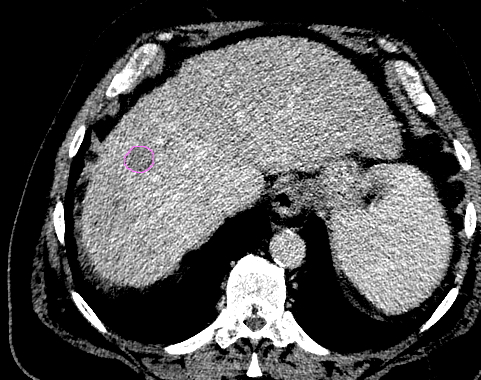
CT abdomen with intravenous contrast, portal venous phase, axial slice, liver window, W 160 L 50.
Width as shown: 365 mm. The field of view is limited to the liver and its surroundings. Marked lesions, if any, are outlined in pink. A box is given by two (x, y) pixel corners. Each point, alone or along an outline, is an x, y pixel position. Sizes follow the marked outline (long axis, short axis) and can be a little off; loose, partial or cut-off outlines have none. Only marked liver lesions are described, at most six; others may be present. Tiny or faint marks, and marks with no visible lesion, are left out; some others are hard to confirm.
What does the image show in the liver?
There is a rounded hypoattenuating lesion mainly in the right lobe, measuring about 22 x 19 mm.
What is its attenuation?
Its attenuation is about 55 HU; the adjacent liver is about 75 HU.